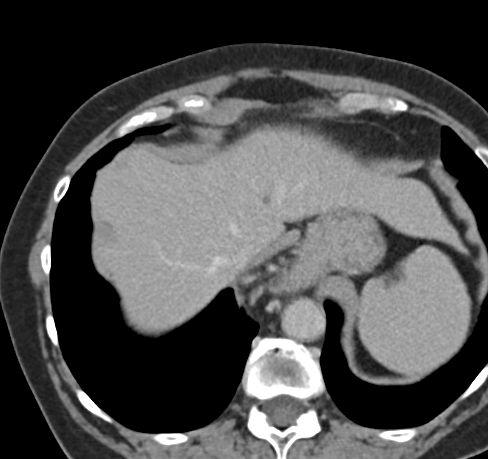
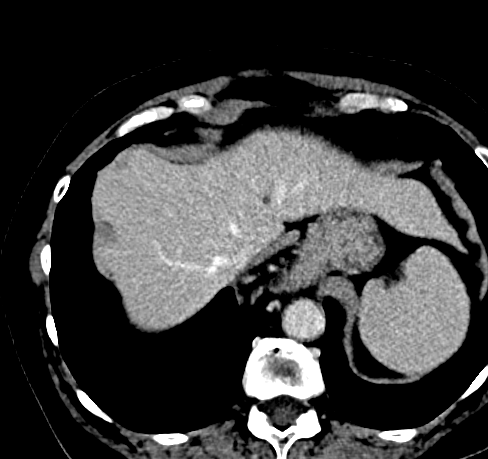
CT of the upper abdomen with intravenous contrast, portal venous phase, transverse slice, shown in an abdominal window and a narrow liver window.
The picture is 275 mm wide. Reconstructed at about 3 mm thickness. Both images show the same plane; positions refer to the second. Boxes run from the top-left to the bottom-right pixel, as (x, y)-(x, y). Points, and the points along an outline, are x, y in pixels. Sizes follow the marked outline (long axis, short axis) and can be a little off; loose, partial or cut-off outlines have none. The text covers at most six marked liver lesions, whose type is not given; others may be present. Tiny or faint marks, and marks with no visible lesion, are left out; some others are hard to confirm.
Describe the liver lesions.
A hypoattenuating lesion is seen in the left liver lobe; it measures about 0.6 cm on this slice. At this size it is too small to characterize.
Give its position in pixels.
Location on the image: (261, 194)-(270, 204).